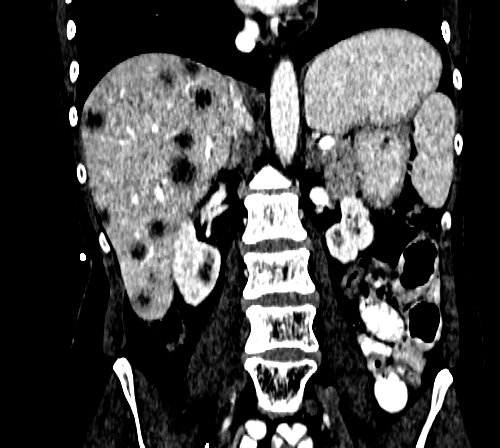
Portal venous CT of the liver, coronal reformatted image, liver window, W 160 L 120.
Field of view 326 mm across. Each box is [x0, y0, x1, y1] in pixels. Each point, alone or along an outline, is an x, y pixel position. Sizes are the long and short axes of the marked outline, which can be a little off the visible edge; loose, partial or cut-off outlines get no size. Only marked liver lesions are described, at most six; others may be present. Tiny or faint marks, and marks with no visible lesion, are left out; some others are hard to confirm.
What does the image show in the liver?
This plane shows ten marked liver lesions. (1) Hypoattenuating lesion, 3.7 x 2.0 cm overall, in the right hepatic lobe, outline 180,131 189,131 192,136 192,144 184,153 193,161 198,170 198,176 197,181 195,183 191,183 190,185 175,185 169,178 170,163 174,156 178,153 174,138. (2) Rounded hypoattenuating, poorly enhancing focal lesion, 1.5 x 1.5 cm, in the right hepatic lobe, outline 87,110 101,110 101,112 104,113 105,121 102,128 99,128 98,130 89,130 86,128 84,115. (3) Hypoattenuating lesion, 1.4 x 1.3 cm, in the right liver lobe, outline 199,87 205,87 206,90 210,90 212,92 212,100 207,107 197,107 195,105 194,92 198,90. (4) 1.2 x 1.1 cm rounded hypoattenuating, poorly enhancing focal lesion in the right lobe, outline 140,292 147,292 150,297 150,303 144,309 139,309 134,305 134,299. (5) Rounded hypoattenuating, poorly enhancing lesion, 1.2 x 1.1 cm, in the right liver lobe, subcapsular, outline 186,60 193,60 199,64 200,70 198,73 195,75 187,75 184,73 182,67 183,62. (6) Rounded poorly enhancing, hypoattenuating lesion, 1.2 x 1.1 cm, in the right liver lobe, outline 134,244 144,244 146,246 147,252 143,259 135,259 132,257 131,248.
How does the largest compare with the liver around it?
Lesion 1 is hypoattenuating to the liver parenchyma by about 90 HU (50 versus 140 HU). It is partially enhancing. Its outline is notched, as when neighboring lesions touch.